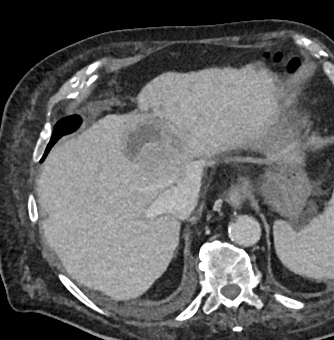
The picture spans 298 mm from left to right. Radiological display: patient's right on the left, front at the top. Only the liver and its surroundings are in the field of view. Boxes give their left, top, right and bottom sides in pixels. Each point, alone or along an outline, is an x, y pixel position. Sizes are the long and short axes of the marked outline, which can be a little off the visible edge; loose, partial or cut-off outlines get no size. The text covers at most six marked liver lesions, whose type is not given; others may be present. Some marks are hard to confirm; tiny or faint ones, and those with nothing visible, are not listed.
Portal venous abdominal CT, transverse slice, soft-tissue window.
On this image: There is a large oval hypoattenuating mass in the liver. This slice passes near its upper end. It is hypoattenuating to the liver parenchyma by about 30 HU (70 versus 100 HU). It enhances only in part, measuring from about 25 to 95 HU. It lies at (157, 142).
Summary: Large oval hypoattenuating mass in the liver.